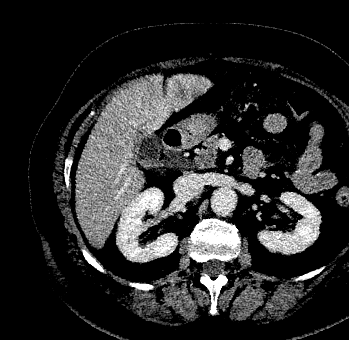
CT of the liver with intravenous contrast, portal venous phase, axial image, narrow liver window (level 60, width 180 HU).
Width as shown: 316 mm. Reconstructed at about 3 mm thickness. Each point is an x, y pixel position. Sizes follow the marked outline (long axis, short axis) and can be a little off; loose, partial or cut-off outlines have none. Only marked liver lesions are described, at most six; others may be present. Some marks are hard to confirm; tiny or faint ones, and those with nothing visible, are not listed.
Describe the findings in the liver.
Two focal liver lesions are marked on this slice. (1) Hypoattenuating lesion, in the left lobe, at (181, 90). It is larger on the slices above. (2) Hypoattenuating focal lesion, in the liver, at (139, 134).
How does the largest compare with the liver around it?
Lesion 1's attenuation is about 50 HU; the adjacent liver is about 75 HU.